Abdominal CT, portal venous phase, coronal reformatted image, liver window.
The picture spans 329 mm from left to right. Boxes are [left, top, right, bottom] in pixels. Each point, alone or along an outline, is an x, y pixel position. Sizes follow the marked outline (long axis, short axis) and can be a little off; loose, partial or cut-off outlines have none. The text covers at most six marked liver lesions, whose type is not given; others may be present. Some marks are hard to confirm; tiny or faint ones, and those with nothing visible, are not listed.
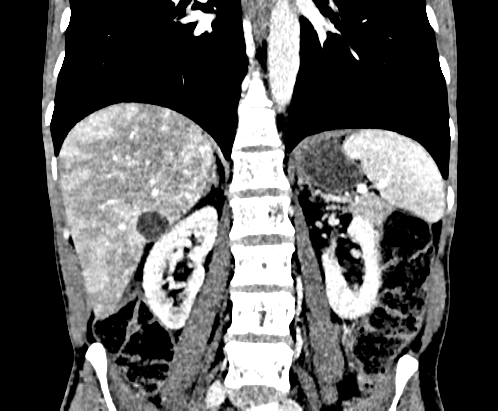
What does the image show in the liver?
There is a hypoattenuating lesion in the right liver lobe, measuring about 21 x 18 mm.
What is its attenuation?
It measures about 25 HU against about 95 HU in the liver around it. Its margin is well defined.
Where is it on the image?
It lies within [137, 212, 168, 238].